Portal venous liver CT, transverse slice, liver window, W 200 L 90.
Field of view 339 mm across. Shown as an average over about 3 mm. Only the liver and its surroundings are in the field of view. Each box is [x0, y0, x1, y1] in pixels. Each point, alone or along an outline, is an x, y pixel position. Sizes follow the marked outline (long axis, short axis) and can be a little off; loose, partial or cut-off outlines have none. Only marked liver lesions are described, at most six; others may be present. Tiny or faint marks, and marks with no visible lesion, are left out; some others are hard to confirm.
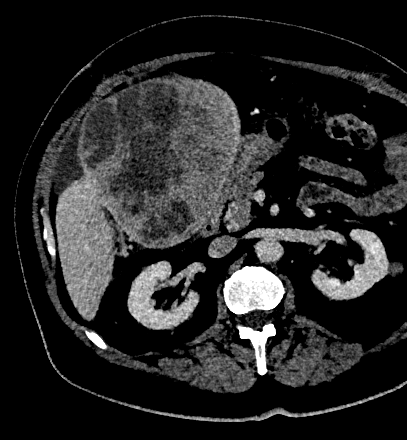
Description: This slice shows a hypoattenuating mass in the liver, abutting the liver capsule, about 146 x 131 mm. Its attenuation is about 50 HU; the adjacent liver is about 100 HU. It enhances only in part, measuring from about 15 to 85 HU. Its outline runs through 166,77 204,79 225,92 235,113 236,155 223,192 198,227 181,240 154,245 129,234 114,218 82,161 80,136 83,134 87,113 98,104 114,100 128,88.
Conclusion: Hypoattenuating mass in the liver, up to 14.6 cm here.